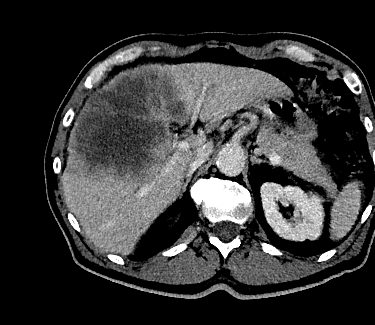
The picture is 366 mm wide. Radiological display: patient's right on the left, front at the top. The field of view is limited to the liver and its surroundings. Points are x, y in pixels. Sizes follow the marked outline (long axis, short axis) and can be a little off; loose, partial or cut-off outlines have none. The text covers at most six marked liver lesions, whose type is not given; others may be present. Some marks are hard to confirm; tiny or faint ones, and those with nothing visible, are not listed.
Portal venous abdominal CT, transverse slice, liver window, W 180 L 80.
On this image: There is a poorly enhancing, hypoattenuating lesion mostly in the right hepatic lobe, measuring about 12.6 x 9.4 cm. Its attenuation is about 40 HU; the adjacent liver is about 85 HU.
Impression: Poorly enhancing, hypoattenuating lesion mostly in the right hepatic lobe, up to 12.6 cm here.